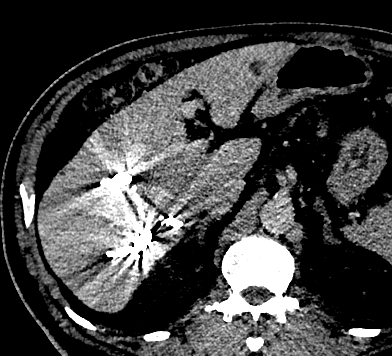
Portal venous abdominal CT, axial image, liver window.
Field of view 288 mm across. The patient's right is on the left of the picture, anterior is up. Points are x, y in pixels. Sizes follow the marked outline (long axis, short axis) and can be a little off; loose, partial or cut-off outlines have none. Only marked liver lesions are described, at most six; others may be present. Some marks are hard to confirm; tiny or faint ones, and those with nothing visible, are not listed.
- Findings: A round hypoattenuating focal lesion is seen in the left liver lobe; it measures about 12 by 10 mm on this slice.
- Appearance: Its attenuation is about 25 HU; the adjacent liver is about 85 HU. It is well circumscribed.
- Position: (256, 66).
- Impression: Round hypoattenuating focal lesion in the left liver lobe, up to 1.2 cm here.